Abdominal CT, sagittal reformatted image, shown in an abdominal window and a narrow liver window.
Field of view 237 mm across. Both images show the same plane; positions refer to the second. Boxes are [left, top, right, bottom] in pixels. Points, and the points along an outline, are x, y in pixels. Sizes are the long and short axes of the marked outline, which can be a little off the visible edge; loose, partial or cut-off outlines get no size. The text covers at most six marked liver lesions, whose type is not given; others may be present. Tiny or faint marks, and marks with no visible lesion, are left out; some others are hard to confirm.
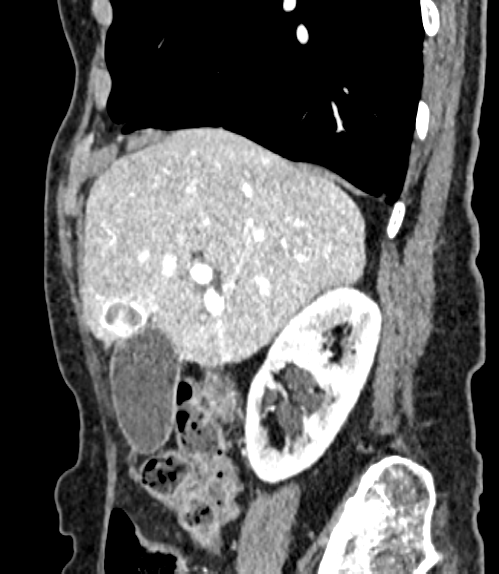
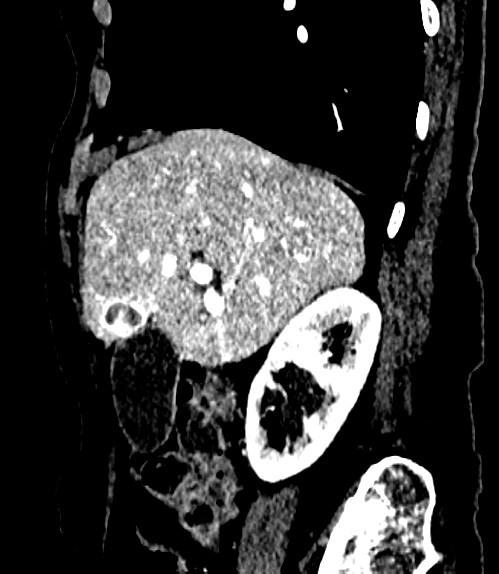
Slightly hyperattenuating lesion in the liver. It is hyperattenuating to the liver parenchyma by about 15 HU (160 versus 145 HU). Position: (121, 319).